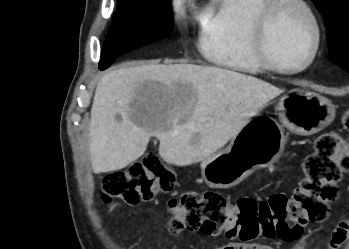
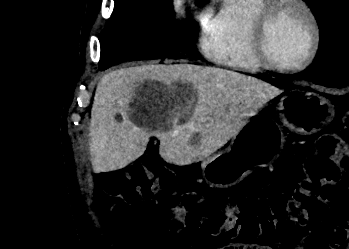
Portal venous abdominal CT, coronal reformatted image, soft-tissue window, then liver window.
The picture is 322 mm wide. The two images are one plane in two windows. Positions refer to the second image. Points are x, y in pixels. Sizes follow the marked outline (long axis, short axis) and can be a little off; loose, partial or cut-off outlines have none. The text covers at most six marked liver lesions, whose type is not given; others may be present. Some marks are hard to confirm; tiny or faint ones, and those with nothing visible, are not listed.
Findings: This plane shows three marked areas, which belong to two liver lesions. (1a) 6.8 x 5.2 cm poorly enhancing, hypoattenuating part in the liver, at (155, 106). (2) Hypoattenuating lesion, 1.4 x 1.2 cm, in the left lobe, at (195, 139). (1b) Hypoattenuating part, 0.9 cm, in the right liver lobe, at (118, 117). Part 1a measures about 50 HU against about 105 HU in the liver around it.
Conclusion: Multiple liver lesions in both lobes, up to 6.8 cm here. All are hypoattenuating to the liver.